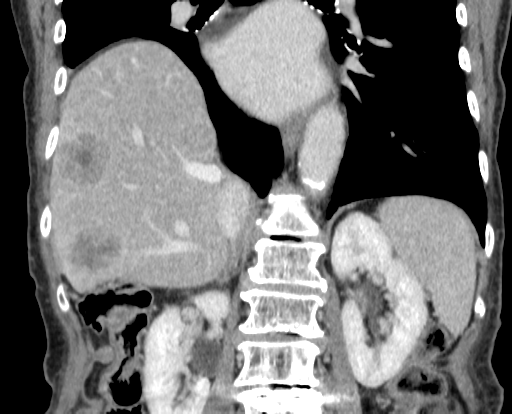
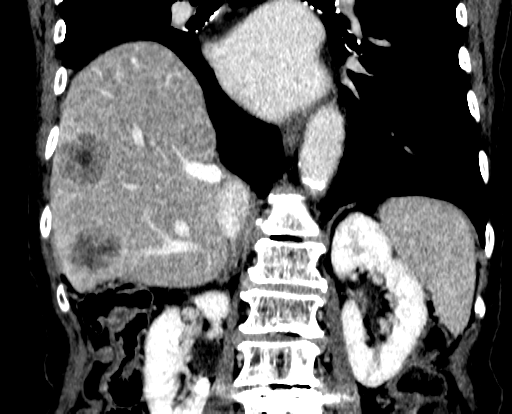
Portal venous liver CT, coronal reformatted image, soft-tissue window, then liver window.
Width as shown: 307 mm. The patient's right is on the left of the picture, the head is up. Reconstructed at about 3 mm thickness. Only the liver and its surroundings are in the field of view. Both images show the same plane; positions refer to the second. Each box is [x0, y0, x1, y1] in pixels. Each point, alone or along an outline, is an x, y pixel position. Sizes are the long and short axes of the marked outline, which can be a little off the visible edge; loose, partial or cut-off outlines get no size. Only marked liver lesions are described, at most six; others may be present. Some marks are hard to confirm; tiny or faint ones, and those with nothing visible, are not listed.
On this image: This plane shows two marked liver lesions. (1) 3.2 x 2.9 cm hypoattenuating lesion in the right lobe, within [58, 133, 108, 184]. (2) Hypoattenuating lesion, 3.2 x 2.7 cm, in the right hepatic lobe, within [70, 228, 120, 273]. Lesion 1's attenuation is about 75 HU; the adjacent liver is about 105 HU. It shows heterogeneous contrast enhancement, from about 40 to 100 HU.
Conclusion: Two liver lesions in the right lobe, the largest 3.2 cm on this plane.